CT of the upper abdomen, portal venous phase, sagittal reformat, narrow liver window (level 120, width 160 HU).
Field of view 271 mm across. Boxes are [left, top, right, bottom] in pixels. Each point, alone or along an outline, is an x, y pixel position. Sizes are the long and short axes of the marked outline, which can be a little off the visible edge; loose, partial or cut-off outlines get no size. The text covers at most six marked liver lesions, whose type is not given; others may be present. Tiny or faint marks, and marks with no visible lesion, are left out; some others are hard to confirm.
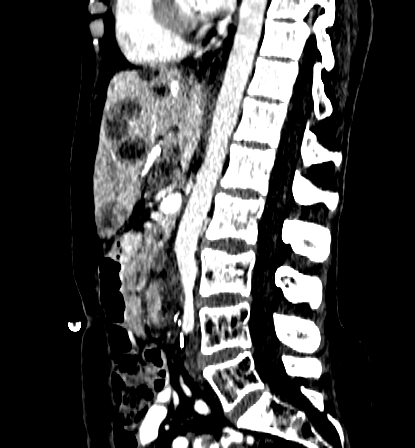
Description: This plane shows three marked areas, which belong to two liver lesions. (1) Large hypoattenuating lesion, mainly in the left lobe, at (124, 181). (2a) Hypoattenuating part in the liver, at (150, 75). (2b) 10 x 9 mm rounded hypoattenuating part in the liver, outline 157,83 166,87 164,96 156,96 154,93 154,85.
Impression: Multiple liver lesions. All are hypoattenuating to the liver.